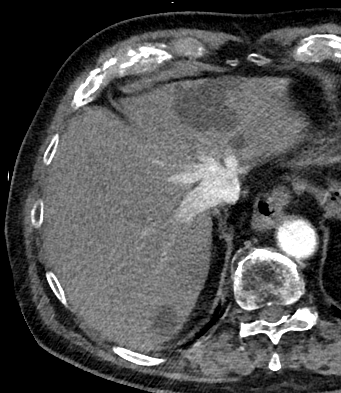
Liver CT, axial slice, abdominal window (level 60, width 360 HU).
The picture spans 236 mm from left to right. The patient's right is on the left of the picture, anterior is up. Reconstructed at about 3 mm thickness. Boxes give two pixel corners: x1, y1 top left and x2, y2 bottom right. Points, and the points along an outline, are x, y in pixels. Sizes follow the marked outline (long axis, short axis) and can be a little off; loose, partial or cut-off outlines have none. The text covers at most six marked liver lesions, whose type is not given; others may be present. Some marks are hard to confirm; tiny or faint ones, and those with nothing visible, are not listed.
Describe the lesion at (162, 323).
Hypoattenuating lesion in the right hepatic lobe, posteriorly. This slice passes near its lower end. It is hypoattenuating to the liver parenchyma by about 45 HU (10 versus 55 HU).
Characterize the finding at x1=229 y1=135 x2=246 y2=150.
Rounded hypoattenuating lesion in the liver, about 13 x 11 mm. Its attenuation is about 5 HU; the adjacent liver is about 50 HU.
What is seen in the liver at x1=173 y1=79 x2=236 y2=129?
Hypoattenuating lesion in the liver, about 49 x 40 mm. Its attenuation is about 10 HU; the adjacent liver is about 50 HU.